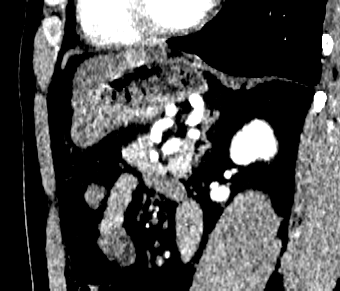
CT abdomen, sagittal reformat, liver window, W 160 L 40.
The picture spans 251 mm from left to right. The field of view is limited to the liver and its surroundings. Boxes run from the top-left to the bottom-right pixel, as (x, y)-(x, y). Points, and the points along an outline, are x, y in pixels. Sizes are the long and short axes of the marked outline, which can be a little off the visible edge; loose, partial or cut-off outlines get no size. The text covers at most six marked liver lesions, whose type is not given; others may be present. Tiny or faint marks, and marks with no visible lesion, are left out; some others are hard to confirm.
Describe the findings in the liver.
Focal lesion in the left liver lobe, subcapsular.
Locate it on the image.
It lies at (138, 57).